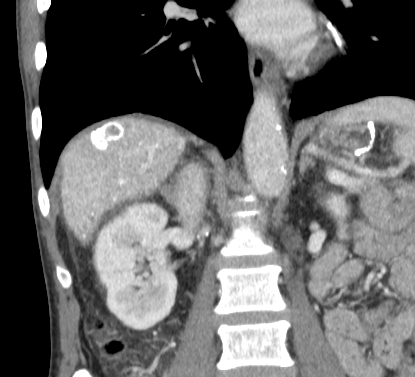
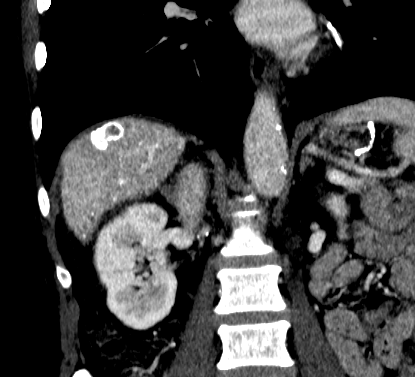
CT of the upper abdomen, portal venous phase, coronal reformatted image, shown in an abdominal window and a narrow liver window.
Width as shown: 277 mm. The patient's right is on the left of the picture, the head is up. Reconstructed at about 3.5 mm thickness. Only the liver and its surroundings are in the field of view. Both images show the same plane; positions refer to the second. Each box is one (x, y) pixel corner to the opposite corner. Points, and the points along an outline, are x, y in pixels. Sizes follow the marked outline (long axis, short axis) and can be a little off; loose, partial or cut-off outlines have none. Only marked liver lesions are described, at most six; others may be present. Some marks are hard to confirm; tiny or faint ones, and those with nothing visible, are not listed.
Description: This plane shows an ovoid hyperattenuating lesion in the right liver lobe, subcapsular, about 2.2 x 1.6 cm. It contains markedly hyperattenuating material (over 500 HU) at (96, 135). Its edge follows 104,123 116,124 119,127 120,132 116,140 110,143 105,149 97,149 93,146 90,133 94,127.
Summary: Ovoid hyperattenuating lesion, 2.2 cm, in the right liver lobe.